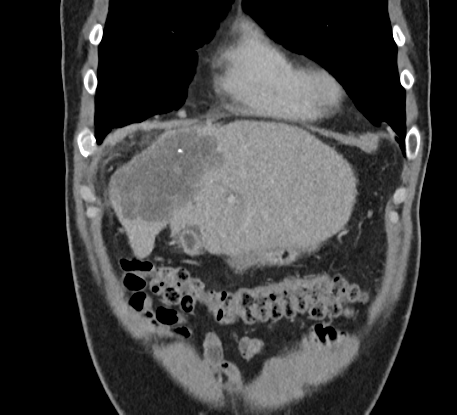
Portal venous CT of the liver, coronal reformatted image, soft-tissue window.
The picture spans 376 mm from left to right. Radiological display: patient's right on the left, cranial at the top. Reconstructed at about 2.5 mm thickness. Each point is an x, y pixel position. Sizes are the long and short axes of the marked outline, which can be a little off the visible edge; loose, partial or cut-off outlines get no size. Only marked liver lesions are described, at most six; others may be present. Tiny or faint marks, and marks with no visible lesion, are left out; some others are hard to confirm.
- Findings: A poorly enhancing, hypoattenuating lesion is seen in the liver; it measures about 10.0 x 5.6 cm on this plane.
- Appearance: It measures about 40 HU against about 90 HU in the liver around it.
- Impression: Poorly enhancing, hypoattenuating lesion in the liver, 10.0 cm on this plane.